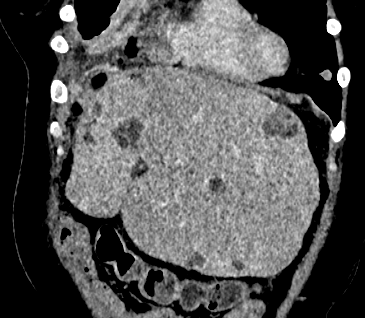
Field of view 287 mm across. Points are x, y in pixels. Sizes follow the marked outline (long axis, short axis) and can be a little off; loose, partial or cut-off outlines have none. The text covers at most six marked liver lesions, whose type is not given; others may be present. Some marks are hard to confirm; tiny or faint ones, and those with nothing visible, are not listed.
CT of the liver, portal venous phase, coronal reformatted image, liver window, W 150 L 70.
- Findings: This plane shows at least six marked liver lesions. (1) Oval hypoattenuating lesion, 2.8 x 2.1 cm, in the liver, at (281, 123). (2) Hypoattenuating, poorly enhancing lesion, 2.6 x 2.1 cm, in the liver, at (127, 134). (3) Hypoattenuating focal lesion, 1.4 x 1.2 cm, in the liver, at (216, 185). (4) 1.4 x 1.1 cm ovoid hypoattenuating, poorly enhancing focal lesion in the liver, at (195, 260). (5) Hypoattenuating lesion, 0.9 cm, in the liver, at (237, 265). (6) Hypoattenuating lesion, 0.8 cm, in the liver, at (88, 138). Lesion 6 is too small to characterize.
- Appearance: Lesion 1 measures about 55 HU against about 85 HU in the liver around it.
- Impression: Multiple liver lesions, up to 2.8 cm here. All are hypoattenuating to the liver.